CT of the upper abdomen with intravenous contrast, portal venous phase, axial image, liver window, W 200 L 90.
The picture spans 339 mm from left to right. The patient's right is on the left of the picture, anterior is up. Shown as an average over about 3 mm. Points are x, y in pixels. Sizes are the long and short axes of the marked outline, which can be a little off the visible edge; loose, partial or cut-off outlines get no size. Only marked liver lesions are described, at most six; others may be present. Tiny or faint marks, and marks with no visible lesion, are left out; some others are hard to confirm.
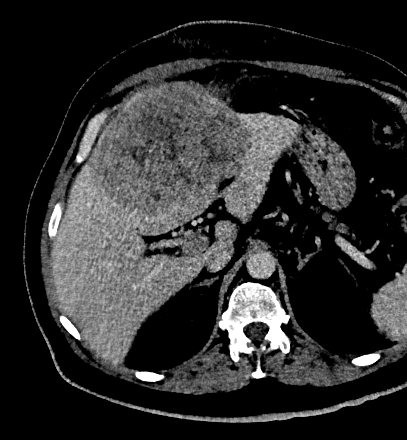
Hypoattenuating mass in the liver, about 132 by 98 mm. It is hypoattenuating to the liver parenchyma by about 30 HU (65 versus 95 HU).